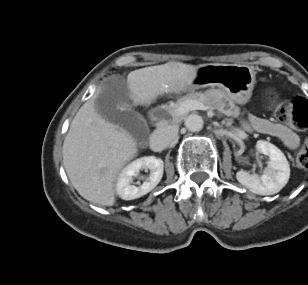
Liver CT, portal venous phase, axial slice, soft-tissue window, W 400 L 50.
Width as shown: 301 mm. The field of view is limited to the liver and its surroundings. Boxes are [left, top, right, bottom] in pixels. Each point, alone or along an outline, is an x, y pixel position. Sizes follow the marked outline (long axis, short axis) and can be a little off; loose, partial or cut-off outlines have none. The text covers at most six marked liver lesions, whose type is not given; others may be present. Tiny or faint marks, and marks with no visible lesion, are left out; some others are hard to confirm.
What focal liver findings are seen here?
Hypoattenuating lesion in the right liver lobe, about 1.1 x 0.9 cm.
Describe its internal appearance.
Its attenuation is about 80 HU; the adjacent liver is about 105 HU.
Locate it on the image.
Its edge follows 102,166 105,166 108,168 107,173 104,175 100,175 98,173 99,168.